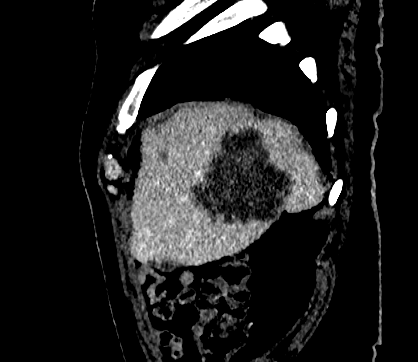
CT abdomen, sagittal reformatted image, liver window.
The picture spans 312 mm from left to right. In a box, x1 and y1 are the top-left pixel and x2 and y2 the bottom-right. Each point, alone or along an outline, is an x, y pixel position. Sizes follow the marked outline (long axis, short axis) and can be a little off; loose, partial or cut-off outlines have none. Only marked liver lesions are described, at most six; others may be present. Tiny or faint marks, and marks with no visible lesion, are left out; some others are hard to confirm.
Findings: Two focal liver lesions are marked on this plane. (1) Hypoattenuating mass lesion, 77 x 67 mm, in the right liver lobe, within x1=191 y1=127 x2=292 y2=224. (2) 8 x 6 mm hypoattenuating focal lesion in the right liver lobe, within x1=159 y1=151 x2=166 y2=160. At this size, lesion 2 is too small to characterize. Lesion 1 measures about 35 HU against about 100 HU in the liver around it.
Summary: Multiple liver lesions in the right lobe, up to 7.7 cm here.